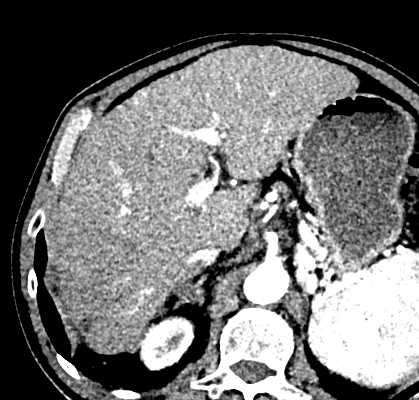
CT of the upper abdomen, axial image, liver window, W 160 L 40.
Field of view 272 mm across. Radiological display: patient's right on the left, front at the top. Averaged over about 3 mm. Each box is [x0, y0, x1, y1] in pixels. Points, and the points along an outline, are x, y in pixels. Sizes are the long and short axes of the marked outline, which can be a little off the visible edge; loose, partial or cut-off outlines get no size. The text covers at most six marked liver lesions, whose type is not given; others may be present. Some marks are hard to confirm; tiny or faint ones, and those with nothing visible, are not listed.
Findings: This slice shows two marked liver lesions. (1) Ovoid hyperattenuating lesion, 11 x 8 mm, in the liver, within [132, 91, 148, 104]. (2) 9 mm hypoattenuating focal lesion in the right liver lobe, toward the back, within [80, 318, 91, 331]. Lesion 1 measures about 80 HU against about 60 HU in the liver around it.
IMPRESSION: Multiple liver lesions, up to 1.1 cm here.